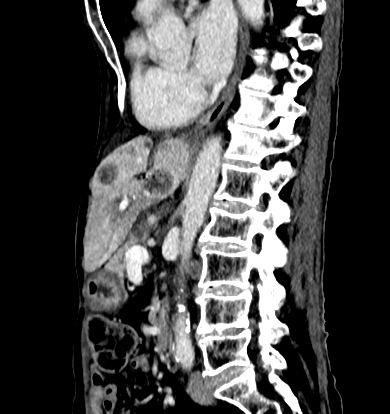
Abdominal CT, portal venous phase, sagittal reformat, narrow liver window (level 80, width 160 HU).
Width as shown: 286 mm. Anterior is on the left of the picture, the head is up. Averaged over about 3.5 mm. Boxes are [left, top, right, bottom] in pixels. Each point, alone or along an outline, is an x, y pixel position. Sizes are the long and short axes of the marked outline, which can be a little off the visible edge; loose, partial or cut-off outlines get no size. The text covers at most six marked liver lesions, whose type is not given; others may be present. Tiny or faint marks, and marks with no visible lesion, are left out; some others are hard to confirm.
Two marked liver lesions are seen on this plane. (1) 2.0 x 1.7 cm rounded hypoattenuating, poorly enhancing focal lesion in the liver, within [146, 172, 171, 193]. (2) 1.7 x 1.4 cm round poorly enhancing, hypoattenuating lesion in the left liver lobe, within [97, 164, 116, 183]. Lesion 1's attenuation is about 55 HU; the adjacent liver is about 95 HU.